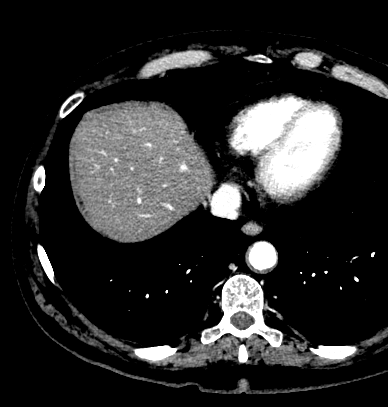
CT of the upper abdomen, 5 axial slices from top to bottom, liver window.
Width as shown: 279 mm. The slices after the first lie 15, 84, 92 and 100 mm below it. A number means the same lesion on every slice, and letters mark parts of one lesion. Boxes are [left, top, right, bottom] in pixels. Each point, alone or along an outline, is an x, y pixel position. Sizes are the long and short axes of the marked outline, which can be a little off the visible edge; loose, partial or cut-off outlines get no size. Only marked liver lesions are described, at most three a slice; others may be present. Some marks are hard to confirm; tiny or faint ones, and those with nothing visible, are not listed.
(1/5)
No marked lesion here.
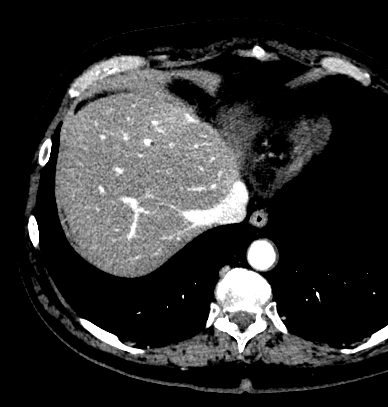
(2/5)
No liver lesion is outlined on this slice.
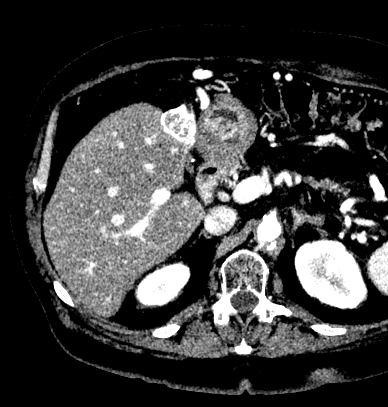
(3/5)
(1) A hyperattenuating lesion is seen in the liver, abutting the liver capsule; it measures about 25 by 20 mm on this slice. It is hyperattenuating to the liver parenchyma by about 65 HU (140 versus 75 HU). Its attenuation is heterogeneous. Location on the image: [163, 107, 192, 138].
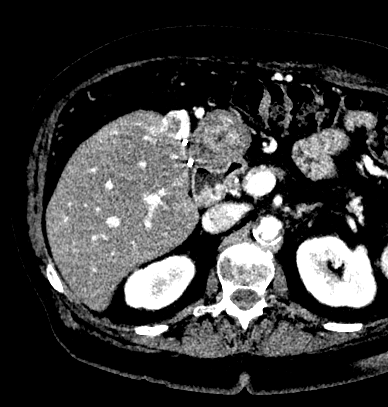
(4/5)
(1) This slice shows a round hyperattenuating lesion in the liver, about 20 by 19 mm. It measures about 120 HU against about 70 HU in the liver around it. It is heterogeneous. Location on the image: [163, 110, 188, 137].
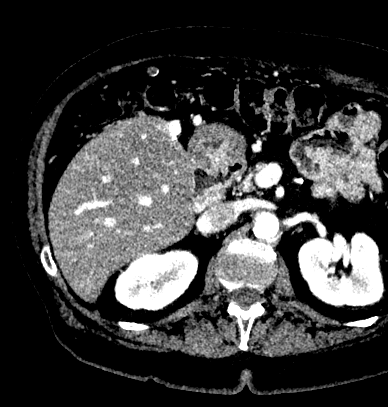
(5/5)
(1) A markedly hyperattenuating lesion is seen in the liver. This slice passes near its lower end. A markedly hyperattenuating focus of over 300 HU lies within it at (175, 123). Location on the image: (176, 128).
Summary: One marked liver lesion is seen on these slices.